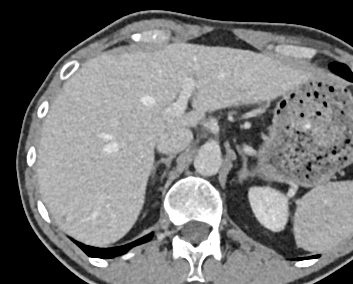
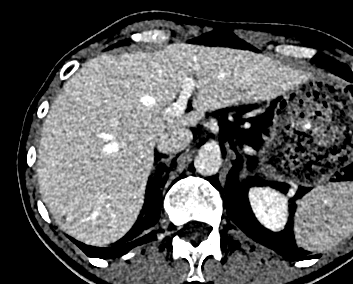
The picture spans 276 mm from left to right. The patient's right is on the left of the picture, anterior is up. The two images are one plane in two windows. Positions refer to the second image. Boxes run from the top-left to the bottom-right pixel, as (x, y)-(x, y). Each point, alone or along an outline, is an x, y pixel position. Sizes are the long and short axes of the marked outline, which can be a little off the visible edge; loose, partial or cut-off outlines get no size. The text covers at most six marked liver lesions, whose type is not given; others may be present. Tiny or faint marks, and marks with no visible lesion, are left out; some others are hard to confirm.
CT of the upper abdomen with intravenous contrast, portal venous phase, axial image, shown in an abdominal window and a narrow liver window.
A hypoattenuating focal lesion is seen in the right hepatic lobe, toward the back. It is larger on the slices above. Location on the image: (64, 219).